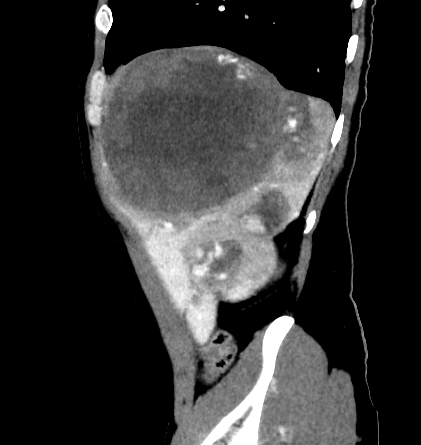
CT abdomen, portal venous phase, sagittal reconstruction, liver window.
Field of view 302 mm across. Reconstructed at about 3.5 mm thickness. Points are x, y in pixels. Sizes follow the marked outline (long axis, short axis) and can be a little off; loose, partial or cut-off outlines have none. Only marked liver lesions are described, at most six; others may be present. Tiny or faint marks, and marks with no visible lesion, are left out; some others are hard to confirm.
- Findings: Three focal liver lesions are marked on this plane. (1) Large hypoattenuating, poorly enhancing lesion, in the right lobe, abutting the liver capsule, at (195, 127). (2) Lobulated mass, 5.6 x 4.4 cm overall, in the right hepatic lobe, at (214, 264). (3) Poorly enhancing, hypoattenuating mass lesion in the right liver lobe, at (271, 209).
- Appearance: Lesion 1's attenuation is about 40 HU; the adjacent liver is about 90 HU.
- Impression: Multiple liver lesions in the right lobe.